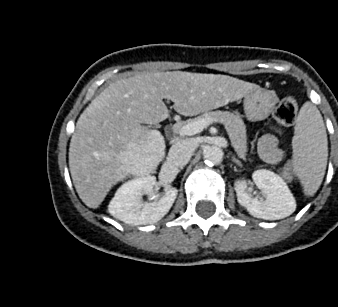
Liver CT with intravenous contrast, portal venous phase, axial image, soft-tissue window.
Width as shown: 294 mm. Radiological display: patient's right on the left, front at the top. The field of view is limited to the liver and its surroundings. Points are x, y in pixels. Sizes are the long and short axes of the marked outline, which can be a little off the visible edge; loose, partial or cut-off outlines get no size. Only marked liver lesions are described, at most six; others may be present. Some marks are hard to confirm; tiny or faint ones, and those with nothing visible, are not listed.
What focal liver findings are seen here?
This slice shows a hyperattenuating lesion mostly in the right hepatic lobe.
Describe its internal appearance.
It measures about 135 HU against about 105 HU in the liver around it.
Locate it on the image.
Location on the image: (143, 157).